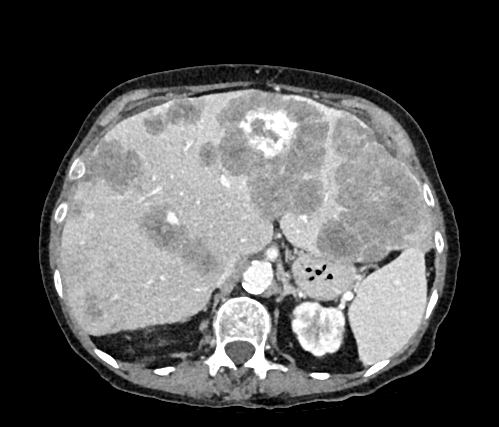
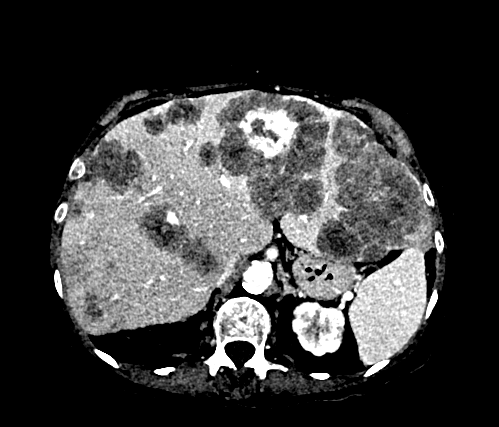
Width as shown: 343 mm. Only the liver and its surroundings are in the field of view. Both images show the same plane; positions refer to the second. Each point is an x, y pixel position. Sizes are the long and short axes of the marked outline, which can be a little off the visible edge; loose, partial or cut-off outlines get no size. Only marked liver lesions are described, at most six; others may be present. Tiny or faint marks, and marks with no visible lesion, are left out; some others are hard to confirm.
CT abdomen, axial image, soft-tissue window, then liver window.
FINDINGS: This slice shows at least six marked areas, which belong to at least three liver lesions. (1a) Large lobulated heterogeneous part mainly in the left lobe, at (279, 144). (1b) Lobulated hypoattenuating part in the liver, 6.7 x 2.6 cm overall, at (160, 227). (1c) Hypoattenuating part, 4.1 x 3.7 cm, mostly in the right hepatic lobe, at (121, 169). (1d) Lobulated hypoattenuating part mostly in the left hepatic lobe, 4.1 x 1.7 cm overall, at (179, 112). (2) Ovoid hypoattenuating lesion in the right liver lobe, posteriorly, at (93, 304). This slice passes near its upper end. (3) Hypoattenuating lesion, 0.9 cm, in the right liver lobe, at (76, 209). Part 1a is heterogeneous, ranging from about 65 to 195 HU. Its outline is notched, as when neighboring lesions touch.
Summary: Multiple liver lesions in both lobes.